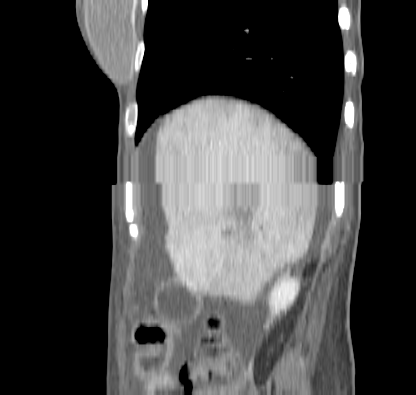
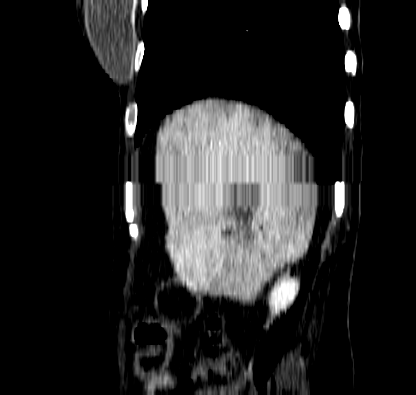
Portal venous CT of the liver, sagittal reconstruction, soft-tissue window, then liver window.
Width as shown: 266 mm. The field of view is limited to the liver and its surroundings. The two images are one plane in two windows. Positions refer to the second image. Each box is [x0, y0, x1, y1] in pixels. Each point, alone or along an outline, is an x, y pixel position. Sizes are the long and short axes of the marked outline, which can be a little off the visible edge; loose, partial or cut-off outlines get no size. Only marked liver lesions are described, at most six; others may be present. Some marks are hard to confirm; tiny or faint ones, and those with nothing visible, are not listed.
A hypoattenuating mass is seen in the right hepatic lobe. It is hypoattenuating to the liver parenchyma by about 55 HU (105 versus 160 HU). It may consist of adjoining lesions. Location on the image: (243, 206).